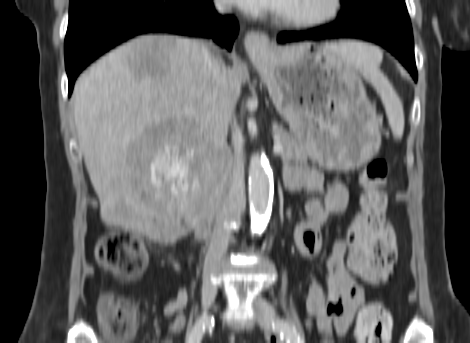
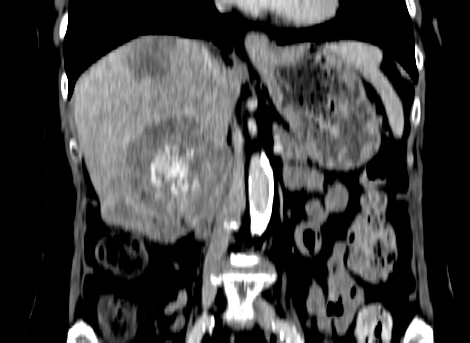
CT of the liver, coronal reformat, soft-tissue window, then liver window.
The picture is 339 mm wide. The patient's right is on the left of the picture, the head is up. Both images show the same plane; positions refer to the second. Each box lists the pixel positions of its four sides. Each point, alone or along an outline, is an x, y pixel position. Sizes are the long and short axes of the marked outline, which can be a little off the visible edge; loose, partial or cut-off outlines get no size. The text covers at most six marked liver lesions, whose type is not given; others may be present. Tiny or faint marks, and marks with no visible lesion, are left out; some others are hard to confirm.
Description: Two marked liver lesions are seen on this plane. (1) Large heterogeneous mass lesion mostly in the right hepatic lobe, at (172, 170). (2) 41 x 34 mm hypoattenuating lesion in the liver, subcapsular, within left=126, top=35, right=175, bottom=82. Lesion 1's attenuation is heterogeneous, from about 60 to 130 HU.
Conclusion: Multiple liver lesions.